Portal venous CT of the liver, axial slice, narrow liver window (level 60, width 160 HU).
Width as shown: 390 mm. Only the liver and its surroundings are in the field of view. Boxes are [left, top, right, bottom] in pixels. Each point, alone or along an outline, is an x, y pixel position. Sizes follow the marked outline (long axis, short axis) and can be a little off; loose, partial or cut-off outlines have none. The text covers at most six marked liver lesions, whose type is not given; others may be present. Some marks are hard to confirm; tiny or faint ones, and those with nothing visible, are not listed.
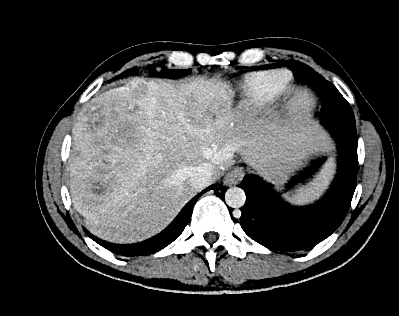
At least two marked liver lesions are seen on this slice. (1) Nearly isoattenuating mass, 133 x 79 mm, mainly in the right lobe, within [73, 84, 149, 209]. (2) Almost isoattenuating mass lesion in the left liver lobe, at (202, 106).